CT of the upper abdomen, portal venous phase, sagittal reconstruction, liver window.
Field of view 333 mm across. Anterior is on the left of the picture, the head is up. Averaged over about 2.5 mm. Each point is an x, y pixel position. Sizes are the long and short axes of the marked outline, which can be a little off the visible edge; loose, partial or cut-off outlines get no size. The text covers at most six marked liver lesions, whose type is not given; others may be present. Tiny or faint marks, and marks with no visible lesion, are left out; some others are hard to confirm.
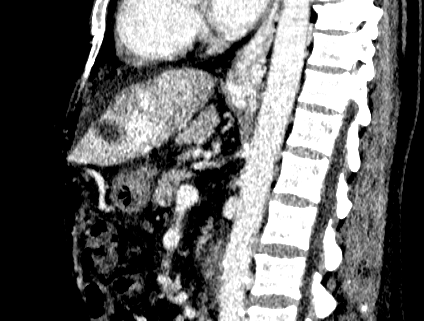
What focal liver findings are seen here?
This plane shows an oval hypoattenuating lesion in the left hepatic lobe. Only its margin lies in this plane.
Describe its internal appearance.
It is hypoattenuating to the liver parenchyma by about 80 HU (30 versus 110 HU).
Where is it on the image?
It lies at (110, 132).